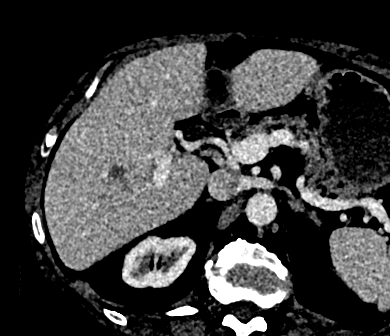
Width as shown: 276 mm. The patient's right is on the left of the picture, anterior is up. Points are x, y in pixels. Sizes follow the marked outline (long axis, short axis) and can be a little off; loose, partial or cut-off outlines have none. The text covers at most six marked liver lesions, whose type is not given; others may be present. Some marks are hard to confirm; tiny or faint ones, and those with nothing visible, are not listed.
Portal venous abdominal CT, axial slice, liver window.
- Findings: This slice shows a hypoattenuating focal lesion in the right hepatic lobe. This slice passes near its upper end.
- Appearance: It is hypoattenuating to the liver parenchyma by about 45 HU (60 versus 105 HU).
- Position: It lies at (118, 173).
- Impression: Hypoattenuating focal lesion in the right hepatic lobe.